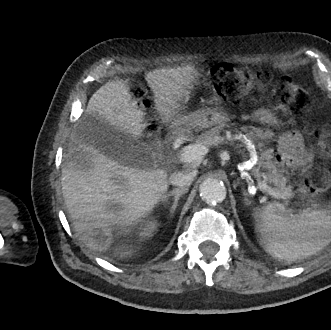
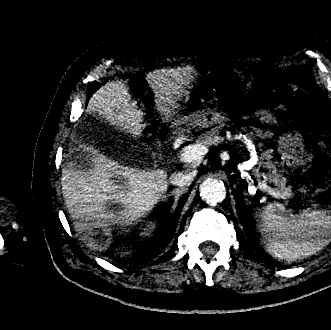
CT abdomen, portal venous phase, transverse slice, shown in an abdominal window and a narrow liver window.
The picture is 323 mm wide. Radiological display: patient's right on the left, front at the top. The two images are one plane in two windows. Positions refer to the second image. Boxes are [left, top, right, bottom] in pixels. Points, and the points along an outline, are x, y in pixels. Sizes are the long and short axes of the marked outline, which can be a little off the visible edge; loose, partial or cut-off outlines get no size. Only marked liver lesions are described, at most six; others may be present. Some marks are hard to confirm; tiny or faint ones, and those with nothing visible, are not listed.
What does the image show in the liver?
This slice shows four marked areas, which belong to three liver lesions. (1) 3.2 x 2.9 cm round hypoattenuating, poorly enhancing lesion in the right hepatic lobe, within [65, 142, 94, 171]. (2a) Hypoattenuating part in the right hepatic lobe, posteriorly, at (99, 236). It is larger on the slices above. (3) Poorly enhancing, hypoattenuating focal lesion in the right lobe, at (121, 184). (2b) Ovoid poorly enhancing, hypoattenuating part, in the right lobe, at (114, 207). It is larger on the slices above.
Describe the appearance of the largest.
Lesion 1's attenuation is about 35 HU; the adjacent liver is about 80 HU.